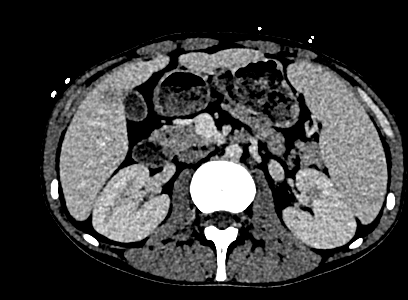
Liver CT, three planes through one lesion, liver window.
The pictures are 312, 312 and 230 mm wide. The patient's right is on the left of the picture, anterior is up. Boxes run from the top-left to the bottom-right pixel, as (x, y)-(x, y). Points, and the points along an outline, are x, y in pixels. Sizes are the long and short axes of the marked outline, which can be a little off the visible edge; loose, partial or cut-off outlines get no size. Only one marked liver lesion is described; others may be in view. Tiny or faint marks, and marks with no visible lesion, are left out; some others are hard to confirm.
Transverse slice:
A rounded hypoattenuating focal lesion is seen in the right liver lobe, toward the front; it measures about 14 x 12 mm on this slice. It measures about 75 HU against about 95 HU in the liver around it. Position: (101, 88)-(118, 103).
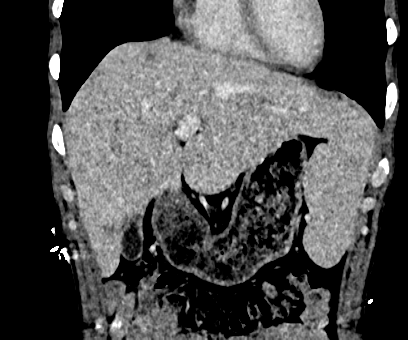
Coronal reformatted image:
Position: (110, 230).
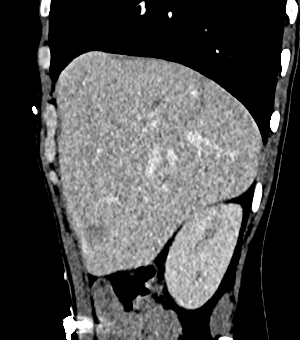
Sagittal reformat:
Location on the image: (95, 231).
Impression: Rounded hypoattenuating focal lesion in the right liver lobe.